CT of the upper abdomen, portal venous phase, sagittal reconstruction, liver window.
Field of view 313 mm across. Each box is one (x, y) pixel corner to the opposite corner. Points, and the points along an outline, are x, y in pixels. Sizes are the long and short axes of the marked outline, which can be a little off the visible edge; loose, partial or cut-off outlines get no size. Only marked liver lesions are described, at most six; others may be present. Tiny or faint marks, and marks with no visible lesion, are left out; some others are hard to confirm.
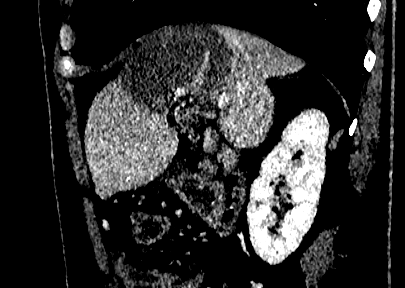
{"findings": "A hypoattenuating, poorly enhancing lesion is seen mostly in the right hepatic lobe, abutting the liver capsule; it measures about 88 x 57 mm on this plane.", "appearance": "It is hypoattenuating to the liver parenchyma by about 45 HU (45 versus 90 HU).", "position": "It lies within (121, 23) to (232, 113).", "impression": "Hypoattenuating, poorly enhancing lesion mostly in the right hepatic lobe, up to 8.8 cm here."}